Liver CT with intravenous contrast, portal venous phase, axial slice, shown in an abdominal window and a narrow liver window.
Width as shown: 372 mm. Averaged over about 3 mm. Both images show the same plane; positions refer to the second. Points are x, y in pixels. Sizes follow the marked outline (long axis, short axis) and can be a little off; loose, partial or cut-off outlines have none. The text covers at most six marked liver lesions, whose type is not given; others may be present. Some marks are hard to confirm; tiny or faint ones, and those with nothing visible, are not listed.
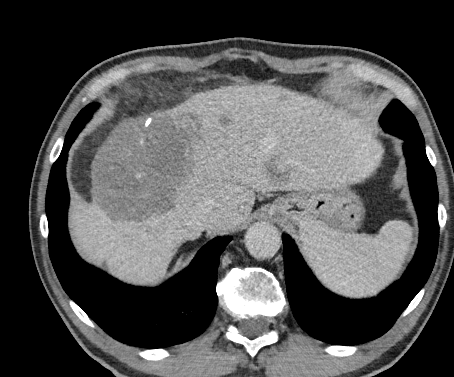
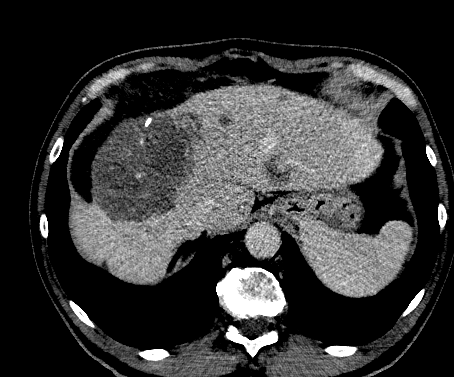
On this image: Four marked liver lesions are seen on this slice. (1) Ovoid hypoattenuating mass lesion, 11.0 x 7.3 cm, mostly in the right hepatic lobe, subcapsular, at (138, 177). (2) 2.6 x 2.0 cm hypoattenuating focal lesion in the left hepatic lobe, at (278, 173). (3) Hypoattenuating lesion, 0.9 x 0.7 cm, in the left liver lobe, at (224, 121). (4) Hypoattenuating lesion, 0.5 x 0.3 cm, in the left hepatic lobe, at (281, 98). Lesion 4 is too small to characterize. Lesion 1 measures about 50 HU against about 100 HU in the liver around it. A markedly hyperattenuating focus of over 500 HU lies within it.
Conclusion: Multiple liver lesions in both lobes, up to 11.0 cm here. All are hypoattenuating to the liver.